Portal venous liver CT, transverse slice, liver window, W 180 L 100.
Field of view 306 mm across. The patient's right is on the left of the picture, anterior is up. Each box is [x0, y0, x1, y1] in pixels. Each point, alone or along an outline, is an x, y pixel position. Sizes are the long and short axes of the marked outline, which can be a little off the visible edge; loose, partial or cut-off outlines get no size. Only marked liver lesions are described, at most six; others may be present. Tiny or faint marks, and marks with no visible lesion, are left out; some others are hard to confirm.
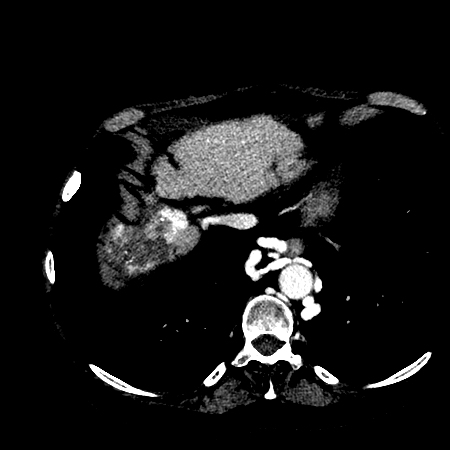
This slice shows a hypoattenuating mass in the right liver lobe. It is hypoattenuating to the liver parenchyma by about 55 HU (65 versus 120 HU). It shows heterogeneous contrast enhancement, from about 40 to 105 HU. Location on the image: (143, 246).